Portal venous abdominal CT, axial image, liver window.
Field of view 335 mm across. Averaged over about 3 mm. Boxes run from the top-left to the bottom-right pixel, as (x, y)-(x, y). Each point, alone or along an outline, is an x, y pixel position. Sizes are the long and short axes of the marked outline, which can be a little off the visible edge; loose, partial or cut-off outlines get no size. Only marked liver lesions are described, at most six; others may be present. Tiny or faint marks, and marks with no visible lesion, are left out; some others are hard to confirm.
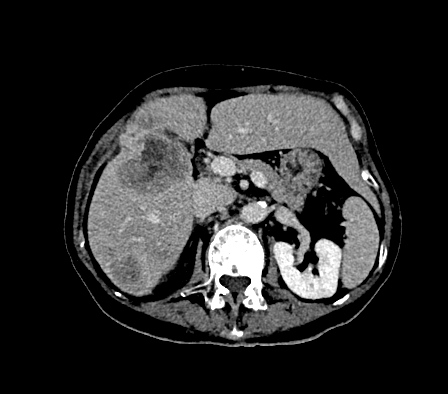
On this image: There are at least three marked areas on this slice; they are parts of at least two liver lesions. (1a) 5.4 x 4.4 cm hypoattenuating part mostly in the right hepatic lobe, within (118, 135)-(189, 193). (2) Hypoattenuating lesion, in the right lobe, toward the back, at (129, 272). It is larger on the slices above. (1b) Mildly hypoattenuating part in the liver, at (148, 122). Part 1a is hypoattenuating to the liver parenchyma by about 25 HU (65 versus 90 HU).
Impression: Multiple liver lesions, up to 5.4 cm here. All are hypoattenuating to the liver.